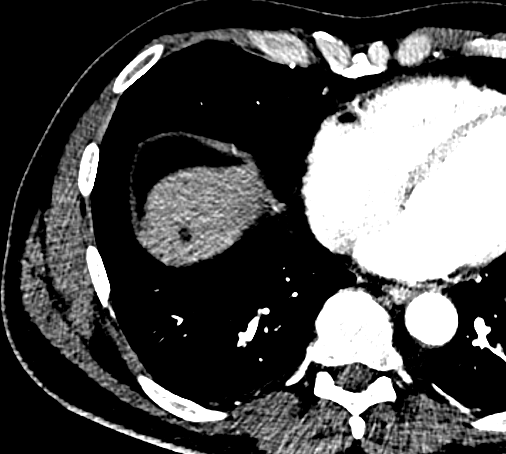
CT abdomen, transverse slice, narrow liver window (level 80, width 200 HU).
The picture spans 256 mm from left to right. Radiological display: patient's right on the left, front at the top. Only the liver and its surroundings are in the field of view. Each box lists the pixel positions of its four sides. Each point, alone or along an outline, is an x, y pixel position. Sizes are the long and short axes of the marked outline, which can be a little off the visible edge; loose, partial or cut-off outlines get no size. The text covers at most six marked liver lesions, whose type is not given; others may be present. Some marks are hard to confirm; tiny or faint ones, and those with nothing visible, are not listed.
- Findings: This slice shows a hypoattenuating lesion in the right liver lobe, about 0.8 x 0.6 cm. At this size it is too small to characterize.
- Position: (181, 228) (186, 228) (190, 231) (191, 236) (188, 242) (183, 242) (180, 239) (178, 232).
- Impression: Hypoattenuating lesion in the right liver lobe, 8 mm on this slice.